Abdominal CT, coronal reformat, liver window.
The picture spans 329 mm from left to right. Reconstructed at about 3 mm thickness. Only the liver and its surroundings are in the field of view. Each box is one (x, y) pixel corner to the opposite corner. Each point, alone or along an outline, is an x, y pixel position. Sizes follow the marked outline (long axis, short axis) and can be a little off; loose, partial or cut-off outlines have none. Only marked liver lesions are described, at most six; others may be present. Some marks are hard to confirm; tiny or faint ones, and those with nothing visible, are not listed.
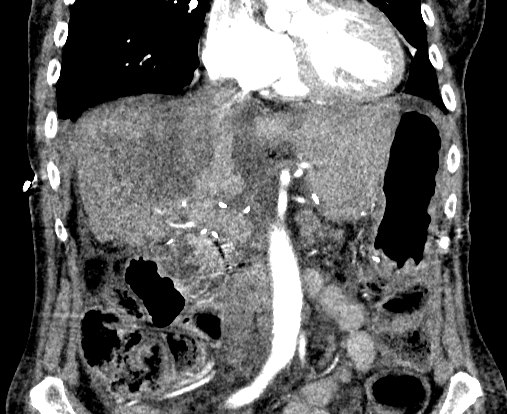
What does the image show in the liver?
There is a large mass lesion mainly in the right lobe.
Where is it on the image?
It lies at (165, 165).